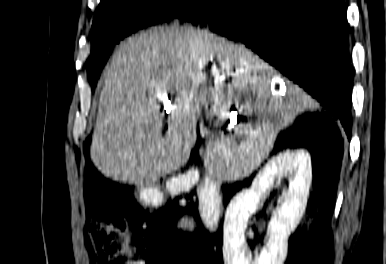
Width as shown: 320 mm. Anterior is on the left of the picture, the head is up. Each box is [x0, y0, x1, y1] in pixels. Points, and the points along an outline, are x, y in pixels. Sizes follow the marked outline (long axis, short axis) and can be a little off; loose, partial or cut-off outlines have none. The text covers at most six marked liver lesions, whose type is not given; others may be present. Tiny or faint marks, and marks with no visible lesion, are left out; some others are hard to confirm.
Portal venous CT of the liver, sagittal reformat, liver window, W 200 L 80.
On this image: Large lesion in the right hepatic lobe, abutting the liver capsule. It lies at (258, 102).
Conclusion: Large lesion in the right hepatic lobe on this plane.